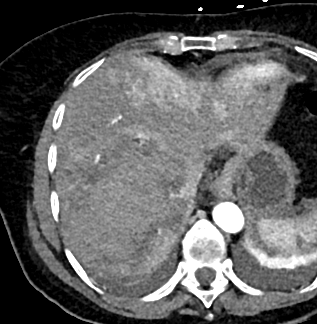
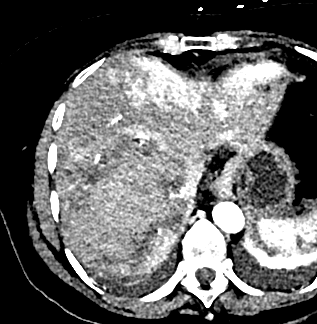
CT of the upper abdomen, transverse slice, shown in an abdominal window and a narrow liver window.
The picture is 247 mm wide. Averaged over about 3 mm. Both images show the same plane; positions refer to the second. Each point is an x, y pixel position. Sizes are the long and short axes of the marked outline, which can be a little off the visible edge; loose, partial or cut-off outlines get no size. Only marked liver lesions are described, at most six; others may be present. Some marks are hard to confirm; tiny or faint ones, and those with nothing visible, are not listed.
Description: This slice shows a large heterogeneous mass mostly in the right hepatic lobe. It is heterogeneous, ranging from about 35 to 95 HU. It lies at (121, 204).
Impression: Large heterogeneous mass mostly in the right hepatic lobe.